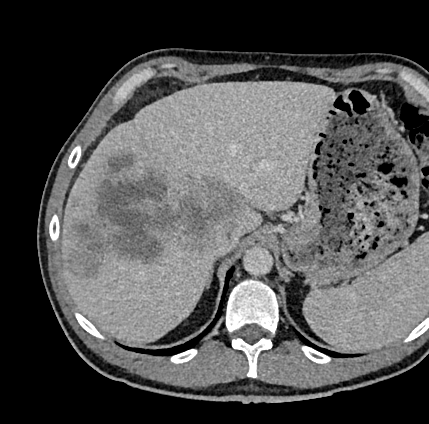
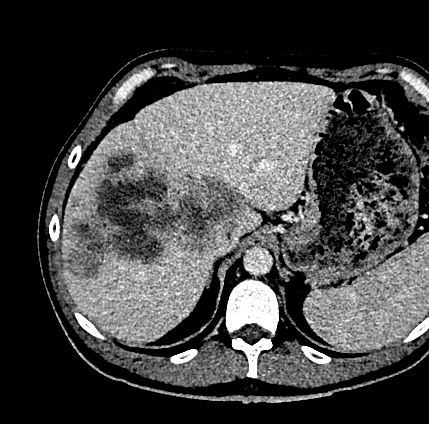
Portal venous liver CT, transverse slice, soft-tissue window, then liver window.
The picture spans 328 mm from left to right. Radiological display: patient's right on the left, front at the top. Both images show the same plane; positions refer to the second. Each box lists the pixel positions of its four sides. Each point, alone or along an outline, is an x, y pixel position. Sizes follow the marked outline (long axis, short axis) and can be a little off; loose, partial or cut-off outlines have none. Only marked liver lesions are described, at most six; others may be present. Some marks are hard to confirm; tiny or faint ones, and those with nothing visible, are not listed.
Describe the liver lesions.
There is a lobulated hypoattenuating lesion mostly in the right hepatic lobe, measuring about 146 x 88 mm overall.
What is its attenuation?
It measures about 50 HU against about 90 HU in the liver around it. It is partially enhancing, ranging from about 15 to 80 HU. It may consist of adjoining lesions.
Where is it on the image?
It lies within left=67, top=152, right=245, bottom=278.